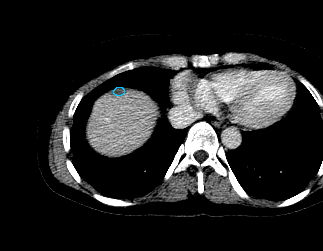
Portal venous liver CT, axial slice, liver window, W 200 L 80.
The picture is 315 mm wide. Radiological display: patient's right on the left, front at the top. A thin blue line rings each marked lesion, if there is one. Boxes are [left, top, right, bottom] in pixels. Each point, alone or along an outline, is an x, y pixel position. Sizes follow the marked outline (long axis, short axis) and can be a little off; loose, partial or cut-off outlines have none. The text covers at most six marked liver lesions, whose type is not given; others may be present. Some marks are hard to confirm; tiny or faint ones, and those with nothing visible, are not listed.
On this image: There is an ovoid hypoattenuating, poorly enhancing focal lesion in the right liver lobe, anteriorly, measuring about 1.0 x 0.7 cm. It is hypoattenuating to the liver parenchyma by about 50 HU (45 versus 95 HU).
IMPRESSION: Ovoid hypoattenuating, poorly enhancing focal lesion in the right liver lobe, 1.0 cm on this slice.